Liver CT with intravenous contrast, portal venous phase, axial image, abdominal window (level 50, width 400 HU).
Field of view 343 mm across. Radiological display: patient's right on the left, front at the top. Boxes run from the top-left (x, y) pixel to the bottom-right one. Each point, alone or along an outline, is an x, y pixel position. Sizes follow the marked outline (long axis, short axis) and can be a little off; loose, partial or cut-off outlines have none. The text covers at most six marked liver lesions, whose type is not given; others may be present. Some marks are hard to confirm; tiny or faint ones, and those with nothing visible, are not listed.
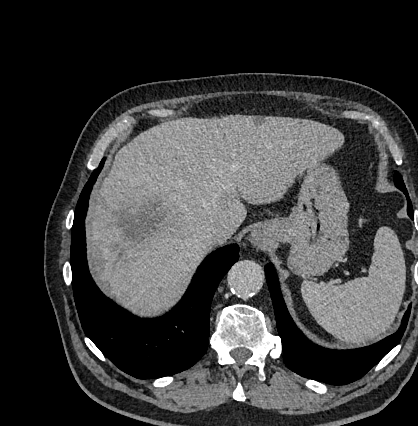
FINDINGS: Three focal liver lesions are marked on this slice. (1) Large mass with heterogeneous contrast enhancement mainly in the right lobe, at (139, 239). (2) Hypoattenuating lesion in the left liver lobe, at (227, 199). (3) Hypoattenuating lesion, 10 x 8 mm, in the left liver lobe, within (253, 115) to (264, 124).
Impression: Three liver lesions in both lobes on this slice.